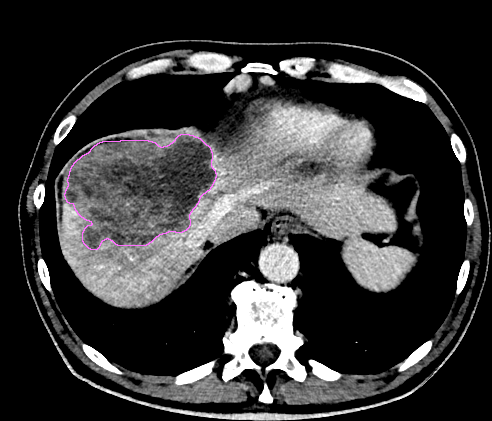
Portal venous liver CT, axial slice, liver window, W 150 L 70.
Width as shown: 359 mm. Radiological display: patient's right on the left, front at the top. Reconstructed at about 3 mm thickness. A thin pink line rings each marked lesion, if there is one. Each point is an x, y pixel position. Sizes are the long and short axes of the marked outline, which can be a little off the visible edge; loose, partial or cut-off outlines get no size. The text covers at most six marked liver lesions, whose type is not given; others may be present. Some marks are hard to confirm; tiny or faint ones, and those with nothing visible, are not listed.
- Findings: A hypoattenuating, poorly enhancing mass lesion is seen mainly in the right lobe; it measures about 11.5 x 8.2 cm on this slice.
- Appearance: Its attenuation is about 45 HU; the adjacent liver is about 90 HU.
- Impression: Hypoattenuating, poorly enhancing mass lesion mainly in the right lobe, up to 11.5 cm here.